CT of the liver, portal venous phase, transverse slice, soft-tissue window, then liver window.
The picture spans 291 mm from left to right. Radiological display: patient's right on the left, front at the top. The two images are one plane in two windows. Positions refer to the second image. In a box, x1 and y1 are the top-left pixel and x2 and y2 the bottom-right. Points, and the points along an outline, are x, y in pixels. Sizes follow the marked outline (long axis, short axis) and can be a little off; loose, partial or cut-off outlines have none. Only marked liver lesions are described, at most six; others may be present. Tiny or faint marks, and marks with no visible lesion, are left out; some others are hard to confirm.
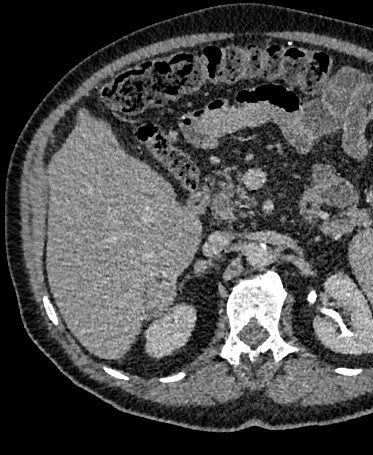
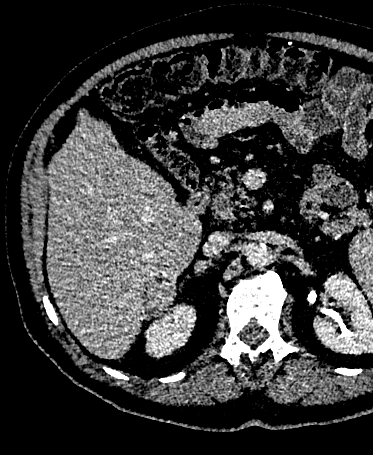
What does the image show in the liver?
Mildly hypoattenuating lesion in the right hepatic lobe, about 31 by 25 mm.
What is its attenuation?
It is hypoattenuating to the liver parenchyma by about 15 HU (65 versus 80 HU). It enhances only in part, measuring from about 15 to 105 HU.
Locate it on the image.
Position: x1=140 y1=276 x2=173 y2=313.